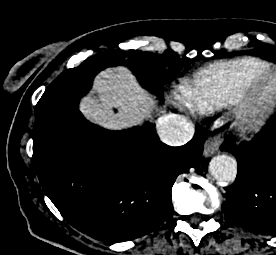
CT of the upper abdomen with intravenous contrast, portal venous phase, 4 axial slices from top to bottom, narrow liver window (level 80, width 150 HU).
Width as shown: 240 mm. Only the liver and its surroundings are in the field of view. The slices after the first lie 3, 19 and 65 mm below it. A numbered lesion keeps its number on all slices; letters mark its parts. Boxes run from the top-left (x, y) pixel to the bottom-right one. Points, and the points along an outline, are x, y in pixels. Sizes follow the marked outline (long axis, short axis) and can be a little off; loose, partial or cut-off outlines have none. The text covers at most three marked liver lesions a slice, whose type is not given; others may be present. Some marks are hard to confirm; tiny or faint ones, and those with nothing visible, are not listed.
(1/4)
(1) A hypoattenuating focal lesion is seen in the right liver lobe; it measures about 6 mm on this slice. At this size it is too small to characterize. It lies within (112, 107) to (117, 113).
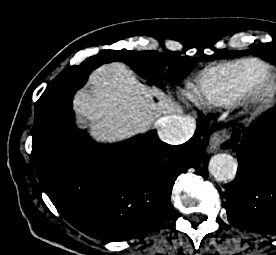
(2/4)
(2) A hypoattenuating lesion is seen in the liver; it measures about 6 by 4 mm on this slice. Location on the image: (153, 97) to (158, 102).
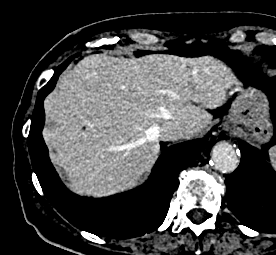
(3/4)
(3) This slice shows a hypoattenuating lesion in the right liver lobe, about 5 mm. It is too small to characterize. Location on the image: (81, 125) to (86, 130).
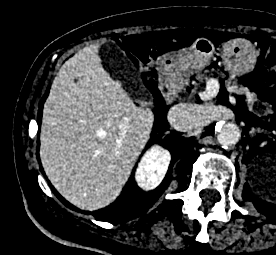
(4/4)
(4) This slice shows a hypoattenuating lesion in the right hepatic lobe, anteriorly, about 5 mm. It is too small to characterize. Its bounding box is (73, 78) to (78, 82).
Summary: Four marked liver lesions are seen on these slices. The largest is 0.8 x 1.0 x 1.1 cm in extent (transverse x anteroposterior x craniocaudal), about 0.36 mL.